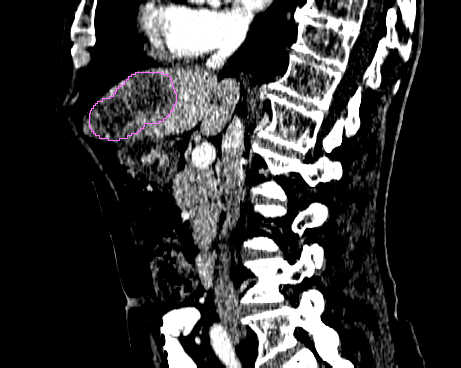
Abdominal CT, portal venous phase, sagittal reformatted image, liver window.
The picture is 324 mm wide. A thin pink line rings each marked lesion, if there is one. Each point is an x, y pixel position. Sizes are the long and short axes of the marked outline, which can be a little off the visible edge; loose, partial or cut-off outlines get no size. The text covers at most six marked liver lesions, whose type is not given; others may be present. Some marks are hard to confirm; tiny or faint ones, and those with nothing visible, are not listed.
A hypoattenuating lesion is seen in the left hepatic lobe; it measures about 6.6 x 3.8 cm on this plane. It is hypoattenuating to the liver parenchyma by about 60 HU (60 versus 120 HU). It is partially enhancing, ranging from about 30 to 100 HU.